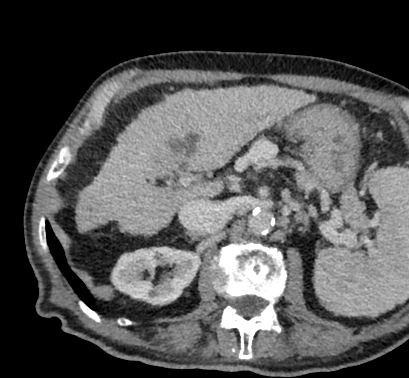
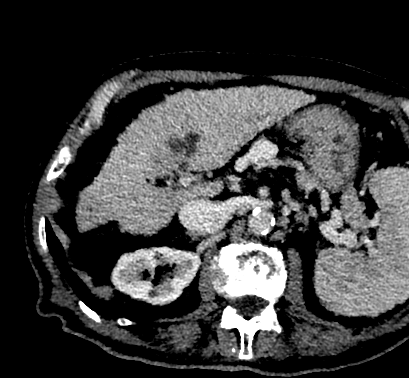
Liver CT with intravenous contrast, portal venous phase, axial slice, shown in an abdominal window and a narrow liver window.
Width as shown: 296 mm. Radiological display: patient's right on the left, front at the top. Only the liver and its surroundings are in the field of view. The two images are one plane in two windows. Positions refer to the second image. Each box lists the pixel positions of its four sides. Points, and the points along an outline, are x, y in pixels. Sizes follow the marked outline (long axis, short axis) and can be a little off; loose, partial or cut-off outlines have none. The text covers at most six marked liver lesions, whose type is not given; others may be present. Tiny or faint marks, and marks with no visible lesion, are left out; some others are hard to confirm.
Hypoattenuating focal lesion in the liver. It is hypoattenuating to the liver parenchyma by about 50 HU (45 versus 95 HU). It is partially enhancing, ranging from about 20 to 80 HU. Location on the image: (182, 149).